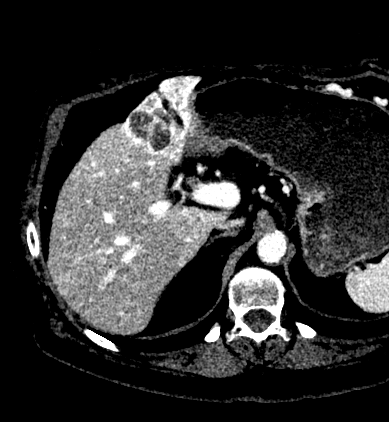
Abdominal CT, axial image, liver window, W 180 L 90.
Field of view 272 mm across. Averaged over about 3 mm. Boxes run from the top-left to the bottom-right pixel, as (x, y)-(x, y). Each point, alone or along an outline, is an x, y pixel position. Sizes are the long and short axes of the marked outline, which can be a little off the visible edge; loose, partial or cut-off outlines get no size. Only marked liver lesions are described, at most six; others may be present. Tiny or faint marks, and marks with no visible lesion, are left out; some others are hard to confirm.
Findings: This slice shows an oval hypoattenuating mass in the liver, about 33 x 25 mm. It is hypoattenuating to the liver parenchyma by about 60 HU (65 versus 125 HU). It is heterogeneous, ranging from about 35 to 125 HU. It lies within (129, 109)-(169, 149).
Summary: Oval hypoattenuating mass, 3.3 cm, in the liver.